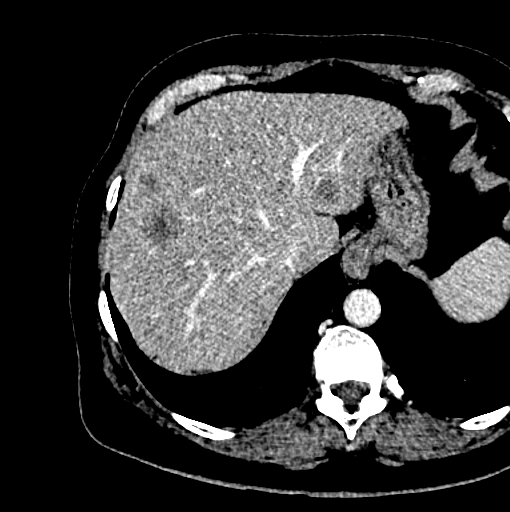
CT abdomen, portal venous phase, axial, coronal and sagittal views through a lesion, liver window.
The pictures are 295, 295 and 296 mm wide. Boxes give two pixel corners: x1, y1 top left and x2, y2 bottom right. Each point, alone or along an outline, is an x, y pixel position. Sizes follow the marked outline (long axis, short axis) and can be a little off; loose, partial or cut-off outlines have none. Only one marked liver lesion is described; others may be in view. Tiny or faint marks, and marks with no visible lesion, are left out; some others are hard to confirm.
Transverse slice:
Hypoattenuating focal lesion in the right lobe, about 2.4 x 2.2 cm. Its attenuation is about 50 HU; the adjacent liver is about 75 HU. Its outline runs through 162,206 167,207 178,216 182,228 181,233 174,240 164,244 154,243 149,240 145,237 142,230 146,215 153,209.
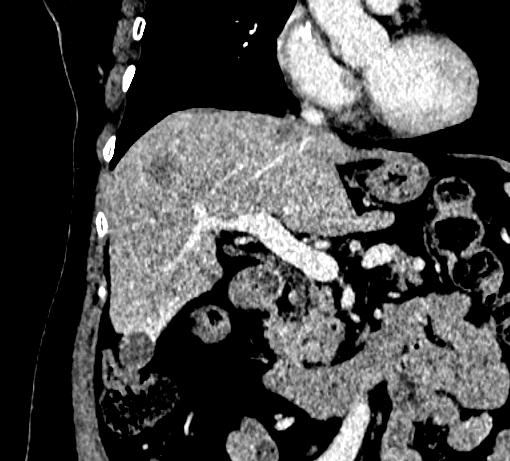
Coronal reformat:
2.2 x 2.2 cm. Outline: 159,150 168,150 171,152 180,162 181,166 176,179 167,186 153,184 147,179 144,172 144,166 148,159.
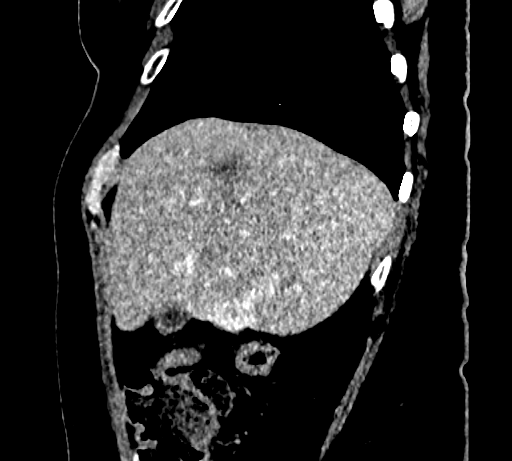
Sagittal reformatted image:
Location on the image: (225, 167).
Conclusion: Hypoattenuating focal lesion in the right lobe.